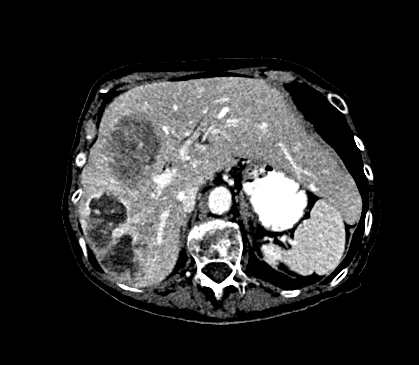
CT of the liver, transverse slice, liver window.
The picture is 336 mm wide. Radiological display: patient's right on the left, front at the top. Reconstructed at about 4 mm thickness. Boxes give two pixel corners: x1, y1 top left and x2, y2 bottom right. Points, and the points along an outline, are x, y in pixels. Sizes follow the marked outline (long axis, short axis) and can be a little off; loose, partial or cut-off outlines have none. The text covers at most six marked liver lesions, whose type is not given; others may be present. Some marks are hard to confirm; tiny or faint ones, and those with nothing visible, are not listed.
FINDINGS: This slice shows two marked liver lesions. (1) Lobulated hypoattenuating lesion in the right lobe, 71 by 38 mm overall, outline 105,194 115,197 125,207 127,217 126,221 118,228 119,233 129,234 134,238 140,239 144,245 141,255 141,271 133,277 119,277 107,271 101,264 102,252 95,248 86,236 85,224 90,212 90,201. (2) 58 by 43 mm ovoid hypoattenuating mass lesion mostly in the right hepatic lobe, outline 129,116 133,116 149,123 153,133 159,142 158,148 154,156 153,173 148,180 135,187 126,186 116,178 110,165 111,158 107,149 108,140 115,125 120,119. Lesion 1 measures about 60 HU against about 135 HU in the liver around it. It is heterogeneous, ranging from about 30 to 125 HU. Its outline is notched, as when neighboring lesions touch.
Summary: Multiple liver lesions in the right lobe, up to 7.1 cm here.